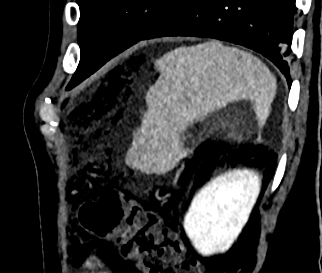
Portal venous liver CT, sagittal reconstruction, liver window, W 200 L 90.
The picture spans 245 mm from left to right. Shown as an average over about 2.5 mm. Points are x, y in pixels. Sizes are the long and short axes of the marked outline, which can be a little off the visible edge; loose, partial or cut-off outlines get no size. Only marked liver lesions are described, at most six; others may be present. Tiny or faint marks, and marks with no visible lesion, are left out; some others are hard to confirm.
There is a hypoattenuating lesion in the right liver lobe, posteriorly, abutting the liver capsule. It is hypoattenuating to the liver parenchyma by about 75 HU (40 versus 115 HU). It is well defined. Position: (236, 122).